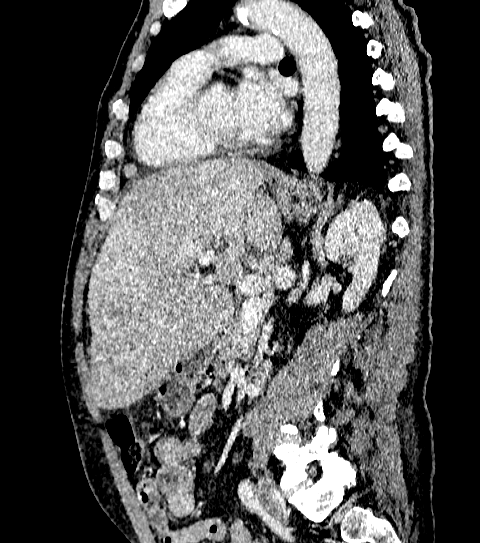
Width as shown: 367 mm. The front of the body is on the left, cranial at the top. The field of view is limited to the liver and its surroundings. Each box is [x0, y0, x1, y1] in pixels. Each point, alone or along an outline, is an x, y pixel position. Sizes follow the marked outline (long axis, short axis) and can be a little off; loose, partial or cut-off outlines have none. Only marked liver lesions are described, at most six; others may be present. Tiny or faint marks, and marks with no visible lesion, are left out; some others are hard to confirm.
Abdominal CT, sagittal reformat, narrow liver window (level 40, width 180 HU).
This plane shows a heterogeneous lesion in the left liver lobe. Position: (123, 308).